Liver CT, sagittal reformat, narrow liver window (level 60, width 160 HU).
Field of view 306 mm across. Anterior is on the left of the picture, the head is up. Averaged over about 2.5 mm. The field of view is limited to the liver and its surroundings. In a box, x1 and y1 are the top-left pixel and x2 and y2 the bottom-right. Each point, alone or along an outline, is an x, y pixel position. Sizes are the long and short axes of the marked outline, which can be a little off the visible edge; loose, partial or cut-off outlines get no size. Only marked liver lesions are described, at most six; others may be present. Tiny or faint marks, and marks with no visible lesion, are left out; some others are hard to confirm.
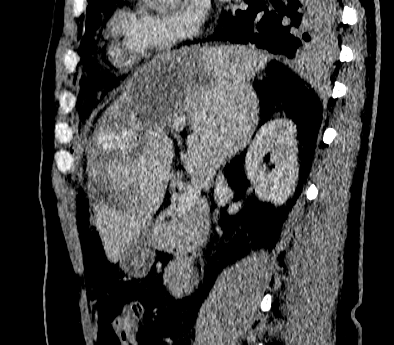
- Findings: This plane shows a large hypoattenuating lesion in the liver.
- Appearance: Its attenuation is about 50 HU; the adjacent liver is about 70 HU. It may consist of adjoining lesions.
- Position: It lies at (158, 90).
- Impression: Large hypoattenuating lesion in the liver on this plane.